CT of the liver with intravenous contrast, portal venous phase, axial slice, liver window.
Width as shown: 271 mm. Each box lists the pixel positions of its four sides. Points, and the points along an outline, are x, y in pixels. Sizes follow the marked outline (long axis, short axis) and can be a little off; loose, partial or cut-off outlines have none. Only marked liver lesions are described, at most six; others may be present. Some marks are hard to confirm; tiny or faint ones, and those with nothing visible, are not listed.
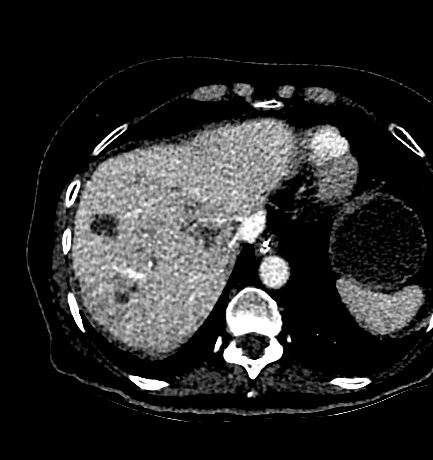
- Findings: Three marked liver lesions are seen on this slice. (1) Hypoattenuating lesion in the liver, at (208, 233). (2) Hypoattenuating, poorly enhancing focal lesion, 1.9 x 1.5 cm, in the right lobe, outline (102, 214) (110, 215) (117, 221) (117, 233) (115, 236) (105, 238) (97, 235) (91, 230) (90, 224) (93, 216). (3) Hypoattenuating focal lesion, in the right lobe, posteriorly, at (123, 289).
- Appearance: Lesion 1's attenuation is about 75 HU; the adjacent liver is about 120 HU.
- Impression: Multiple liver lesions. All are hypoattenuating to the liver.